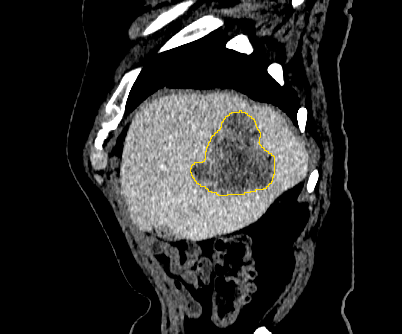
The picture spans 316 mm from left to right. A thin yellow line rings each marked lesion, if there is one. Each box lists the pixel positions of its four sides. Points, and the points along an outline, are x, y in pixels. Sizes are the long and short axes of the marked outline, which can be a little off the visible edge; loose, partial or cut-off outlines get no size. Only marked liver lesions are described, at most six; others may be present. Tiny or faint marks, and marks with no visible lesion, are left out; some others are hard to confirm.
CT of the upper abdomen, portal venous phase, sagittal reformatted image, liver window, W 200 L 80.
- Findings: This plane shows a hypoattenuating mass in the right hepatic lobe, about 67 x 60 mm.
- Appearance: Its attenuation is about 55 HU; the adjacent liver is about 110 HU. It enhances only in part, measuring from about 25 to 85 HU.
- Impression: Hypoattenuating mass in the right hepatic lobe, 6.7 cm on this plane.